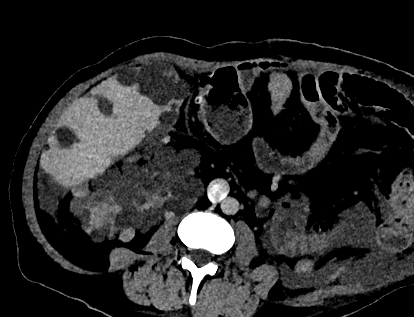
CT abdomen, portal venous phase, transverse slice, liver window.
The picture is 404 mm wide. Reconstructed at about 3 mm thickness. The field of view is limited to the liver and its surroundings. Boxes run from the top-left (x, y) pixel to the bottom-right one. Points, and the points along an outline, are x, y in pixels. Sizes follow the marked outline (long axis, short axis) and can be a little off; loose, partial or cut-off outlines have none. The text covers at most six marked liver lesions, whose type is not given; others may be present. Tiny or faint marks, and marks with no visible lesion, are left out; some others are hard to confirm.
{"findings": "This slice shows five marked areas, which belong to four liver lesions. (1a) Large lobulated hypoattenuating part, mostly in the left hepatic lobe, subcapsular, at (156, 80). It is larger on the slices above. (2) 24 x 21 mm round hypoattenuating lesion in the right hepatic lobe, outline 62,126 68,127 75,134 77,138 77,141 74,142 69,147 59,146 56,139 55,131 57,128. (3) Hypoattenuating focal lesion, 22 x 14 mm, mostly in the right hepatic lobe, outline 99,96 106,98 112,103 111,114 105,115 100,111 97,104 97,97. (1b) Round hypoattenuating part, in the liver, at (166, 118). It is larger on the slices above. (4) Hypoattenuating focal lesion in the right lobe, at (47, 147).", "appearance": "Part 1a measures about 10 HU against about 80 HU in the liver around it. It may consist of adjoining lesions.", "impression": "Multiple liver lesions in both lobes. All are hypoattenuating to the liver."}